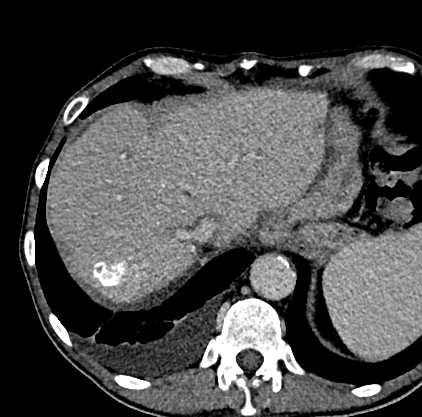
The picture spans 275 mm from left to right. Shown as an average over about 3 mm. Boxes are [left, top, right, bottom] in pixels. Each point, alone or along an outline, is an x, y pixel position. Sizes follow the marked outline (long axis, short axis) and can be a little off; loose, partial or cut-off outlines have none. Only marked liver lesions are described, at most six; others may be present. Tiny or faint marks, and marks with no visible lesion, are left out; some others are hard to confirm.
Abdominal CT, axial slice, liver window, W 200 L 70.
On this image: A hyperattenuating lesion is seen in the right liver lobe, toward the back; it measures about 1.9 x 1.5 cm on this slice. It is hyperattenuating to the liver parenchyma by about 70 HU (150 versus 80 HU). Its outline runs through 101,263 115,264 120,267 121,277 113,285 103,285 95,278 95,268.
Impression: Hyperattenuating lesion, 1.9 cm, in the right liver lobe.